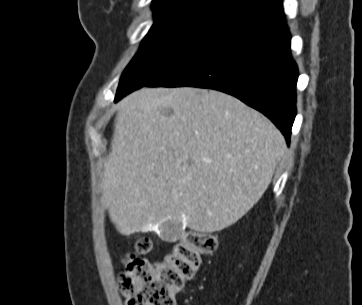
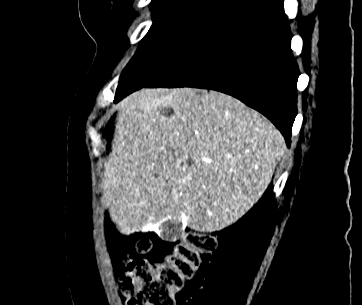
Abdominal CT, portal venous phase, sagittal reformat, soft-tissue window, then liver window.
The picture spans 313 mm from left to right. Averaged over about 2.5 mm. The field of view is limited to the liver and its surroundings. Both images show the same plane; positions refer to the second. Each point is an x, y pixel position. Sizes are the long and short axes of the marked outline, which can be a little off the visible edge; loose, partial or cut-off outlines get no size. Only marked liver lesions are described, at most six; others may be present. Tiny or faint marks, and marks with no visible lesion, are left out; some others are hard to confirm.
Four focal liver lesions are marked on this plane. (1) 22 x 20 mm rounded hypoattenuating, poorly enhancing lesion in the right hepatic lobe, subcapsular, at (171, 229). (2) Rounded hypoattenuating, poorly enhancing lesion in the right lobe, at (167, 112). This plane passes near its edge. (3) 6 mm hypoattenuating focal lesion in the right liver lobe, at (189, 161). (4) Hypoattenuating focal lesion, 4 mm, in the right liver lobe, at (155, 175). Lesions 3 and 4 are too small to characterize. Lesion 1 is hypoattenuating to the liver parenchyma by about 35 HU (45 versus 80 HU).